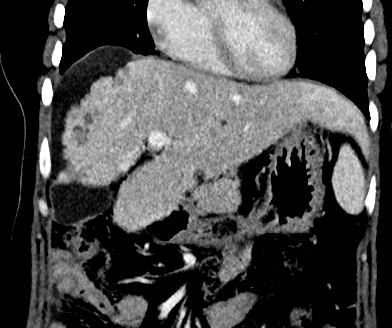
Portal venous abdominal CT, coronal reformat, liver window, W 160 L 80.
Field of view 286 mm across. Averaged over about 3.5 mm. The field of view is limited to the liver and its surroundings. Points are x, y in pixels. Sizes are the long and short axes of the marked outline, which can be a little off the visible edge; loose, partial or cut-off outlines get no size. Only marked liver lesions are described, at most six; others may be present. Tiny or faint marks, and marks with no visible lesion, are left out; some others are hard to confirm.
{"findings": "This plane shows two marked liver lesions. (1) Hypoattenuating lesion, 2.4 x 1.1 cm, in the right hepatic lobe, at (80, 132). (2) Hypoattenuating focal lesion, 0.4 cm, in the liver, at (223, 122). At this size, lesion 2 is too small to characterize.", "appearance": "Lesion 1 is hypoattenuating to the liver parenchyma by about 25 HU (75 versus 100 HU).", "impression": "Multiple liver lesions, up to 2.4 cm here."}